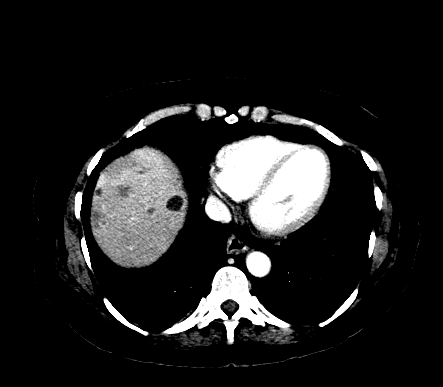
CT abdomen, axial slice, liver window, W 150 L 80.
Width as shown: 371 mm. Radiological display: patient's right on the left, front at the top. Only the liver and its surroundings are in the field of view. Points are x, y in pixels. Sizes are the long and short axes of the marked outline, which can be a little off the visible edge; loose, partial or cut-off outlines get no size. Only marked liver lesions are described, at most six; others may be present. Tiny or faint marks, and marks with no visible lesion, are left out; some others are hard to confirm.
FINDINGS: Four marked liver lesions are seen on this slice. (1) 15 x 12 mm rounded hypoattenuating lesion in the liver, at (175, 203). (2) Hypoattenuating focal lesion in the right lobe, at (124, 190). It is larger on the slices below. (3) 4 mm hypoattenuating focal lesion in the right hepatic lobe, subcapsular, at (98, 192). (4) Hypoattenuating lesion, 4 mm, in the right lobe, at (150, 211). Lesions 3 and 4 are too small to characterize. Lesion 1's attenuation is about 10 HU; the adjacent liver is about 100 HU. It is well defined.
Impression: Multiple liver lesions, up to 1.5 cm here. All are hypoattenuating to the liver.